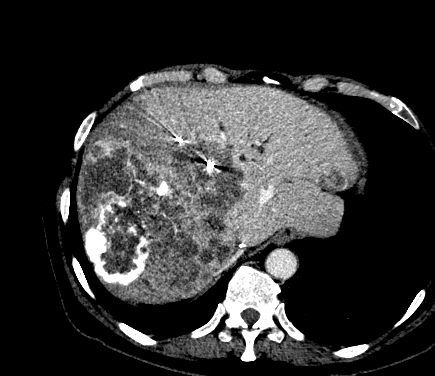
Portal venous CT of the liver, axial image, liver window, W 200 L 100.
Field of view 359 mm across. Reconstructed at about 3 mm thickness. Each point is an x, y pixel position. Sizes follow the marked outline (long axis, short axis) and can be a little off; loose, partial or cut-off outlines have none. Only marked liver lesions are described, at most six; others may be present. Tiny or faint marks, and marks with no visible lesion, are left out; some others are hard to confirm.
Description: This slice shows two marked liver lesions. (1) Large lobulated heterogeneous lesion in the liver, subcapsular, at (163, 248). (2) Hypoattenuating focal lesion, 21 by 18 mm, in the left lobe, at (332, 181). Lesion 1 could be a cluster of lesions or two adjacent lesions that have merged. It contains markedly hyperattenuating material (over 300 HU).
IMPRESSION: Two liver lesions in both lobes on this slice.